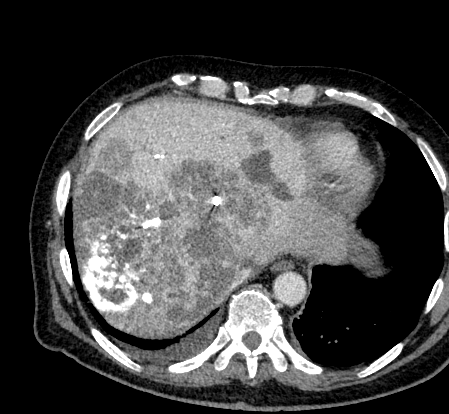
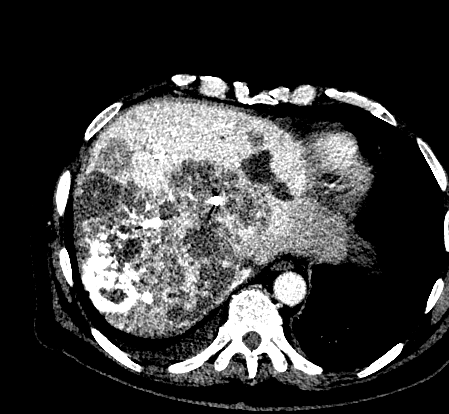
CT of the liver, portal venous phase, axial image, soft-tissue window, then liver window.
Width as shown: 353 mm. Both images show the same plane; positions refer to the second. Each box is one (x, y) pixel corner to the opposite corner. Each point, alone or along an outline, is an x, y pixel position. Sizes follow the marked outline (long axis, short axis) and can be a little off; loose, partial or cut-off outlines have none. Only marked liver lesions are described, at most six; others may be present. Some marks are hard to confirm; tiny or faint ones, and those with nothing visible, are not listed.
This slice shows three marked areas that join into one lesion outside it. (1a) Large lobulated heterogeneous part, in the liver, subcapsular, at (151, 262). (1b) Hypoattenuating part in the left lobe, 50 by 30 mm overall, outline 260,148 265,148 270,151 272,160 267,167 279,176 282,183 289,187 291,196 288,200 283,201 273,192 263,190 257,184 248,181 245,176 240,173 238,169 240,160 249,157. (1c) 14 by 12 mm rounded hypoattenuating part in the left hepatic lobe, outline 251,131 262,134 263,142 260,145 254,146 250,142 248,134. Part 1a's attenuation is heterogeneous, from about 35 to 240 HU. Its outline is notched, as when neighboring lesions touch. A markedly hyperattenuating focus of over 500 HU lies within it at (90, 280).